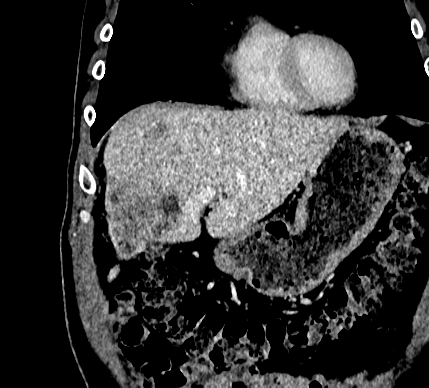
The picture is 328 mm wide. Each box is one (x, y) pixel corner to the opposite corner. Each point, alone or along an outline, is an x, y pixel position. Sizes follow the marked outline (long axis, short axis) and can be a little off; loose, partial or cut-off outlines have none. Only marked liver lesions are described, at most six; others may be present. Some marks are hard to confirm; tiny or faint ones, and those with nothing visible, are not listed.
Portal venous liver CT, coronal reformatted image, liver window.
- Findings: Two focal liver lesions are marked on this plane. (1) Large hypoattenuating mass in the liver, at (139, 212). This plane passes near its edge. (2) Round hypoattenuating lesion, 11 by 10 mm, in the liver, outline 159,124 165,125 167,128 167,132 163,136 158,136 155,134 155,128.
- Appearance: Lesion 1's attenuation is about 65 HU; the adjacent liver is about 90 HU. It enhances only in part, measuring from about 30 to 90 HU.
- Impression: Two liver lesions on this plane.